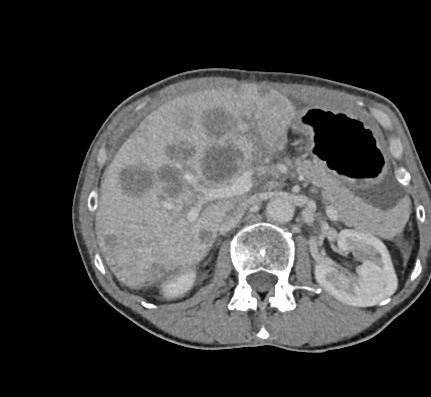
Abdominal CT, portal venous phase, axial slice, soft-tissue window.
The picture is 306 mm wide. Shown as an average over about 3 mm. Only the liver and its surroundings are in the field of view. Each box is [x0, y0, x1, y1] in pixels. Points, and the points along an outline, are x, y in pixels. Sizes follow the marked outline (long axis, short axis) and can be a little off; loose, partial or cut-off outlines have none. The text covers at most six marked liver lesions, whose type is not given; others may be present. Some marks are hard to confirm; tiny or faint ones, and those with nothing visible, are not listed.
This slice shows six marked areas, which belong to five liver lesions. (1a) Poorly enhancing, hypoattenuating part, 95 by 50 mm overall, in the liver, within [119, 107, 243, 197]. (1b) 13 by 9 mm ovoid hypoattenuating part in the liver, within [180, 111, 192, 128]. (2) 11 by 10 mm round hypoattenuating lesion in the right hepatic lobe, toward the back, within [150, 263, 164, 276]. (3) Poorly enhancing, hypoattenuating lesion, 10 by 10 mm, in the liver, within [199, 230, 212, 242]. (4) 10 by 10 mm rounded hypoattenuating, poorly enhancing focal lesion in the right lobe, within [104, 235, 117, 247]. (5) 8 mm hypoattenuating lesion in the left liver lobe, within [259, 87, 268, 96]. Part 1a measures about 45 HU against about 95 HU in the liver around it. Its outline is notched, as when neighboring lesions touch.